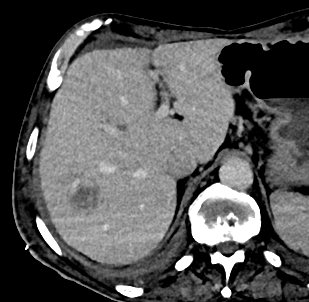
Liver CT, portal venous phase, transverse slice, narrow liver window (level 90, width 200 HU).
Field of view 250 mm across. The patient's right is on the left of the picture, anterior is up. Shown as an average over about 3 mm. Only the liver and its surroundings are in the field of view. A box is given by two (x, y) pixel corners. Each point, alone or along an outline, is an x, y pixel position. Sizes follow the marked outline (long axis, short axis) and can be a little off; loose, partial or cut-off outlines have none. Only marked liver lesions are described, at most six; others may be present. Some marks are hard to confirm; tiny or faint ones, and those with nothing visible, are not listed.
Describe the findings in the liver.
A rounded hypoattenuating lesion is seen in the right hepatic lobe; it measures about 25 by 22 mm on this slice.
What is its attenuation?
It measures about 75 HU against about 105 HU in the liver around it.
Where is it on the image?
Its outline runs through (83, 183) (93, 185) (98, 189) (96, 204) (94, 207) (88, 210) (76, 209) (71, 204) (69, 199) (76, 187) (79, 184).